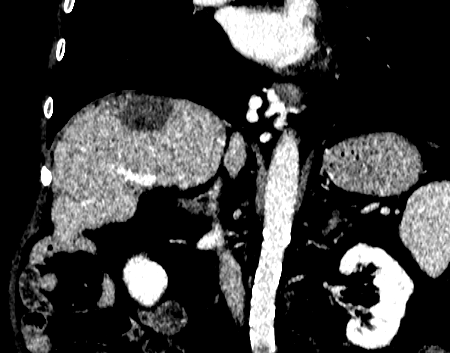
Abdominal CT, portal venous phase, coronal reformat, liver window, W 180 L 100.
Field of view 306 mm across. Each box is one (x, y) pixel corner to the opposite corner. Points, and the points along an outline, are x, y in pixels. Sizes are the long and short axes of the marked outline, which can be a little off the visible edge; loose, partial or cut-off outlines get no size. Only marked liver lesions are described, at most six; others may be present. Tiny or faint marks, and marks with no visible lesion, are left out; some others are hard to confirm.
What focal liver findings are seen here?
This plane shows an oval poorly enhancing, hypoattenuating lesion in the right lobe, abutting the liver capsule, about 38 x 26 mm.
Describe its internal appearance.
It measures about 55 HU against about 120 HU in the liver around it.
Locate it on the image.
Position: (117, 94) to (172, 131).